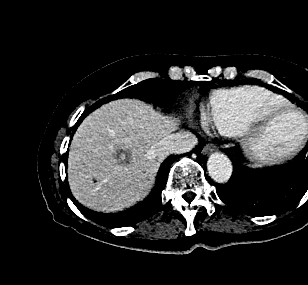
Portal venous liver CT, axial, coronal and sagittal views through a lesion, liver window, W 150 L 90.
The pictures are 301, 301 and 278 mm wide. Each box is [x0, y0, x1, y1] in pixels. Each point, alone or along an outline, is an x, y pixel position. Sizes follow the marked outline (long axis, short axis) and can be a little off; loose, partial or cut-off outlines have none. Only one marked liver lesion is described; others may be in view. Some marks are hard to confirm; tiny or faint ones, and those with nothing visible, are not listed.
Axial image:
Round hypoattenuating focal lesion in the right liver lobe, about 20 x 18 mm. It measures about 75 HU against about 105 HU in the liver around it. Location on the image: [113, 148, 132, 165].
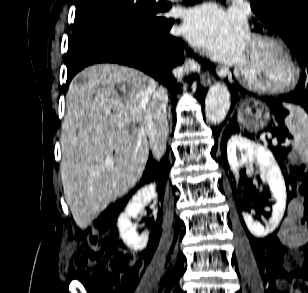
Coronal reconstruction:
19 x 18 mm. Location on the image: [114, 82, 132, 99].
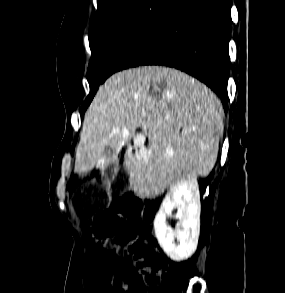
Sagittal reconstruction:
22 x 17 mm. It lies within [148, 80, 166, 99].
Impression: The lesion spans 20 mm transverse, 19 mm anteroposterior and 20 mm craniocaudal, volume about 3.4 mL.